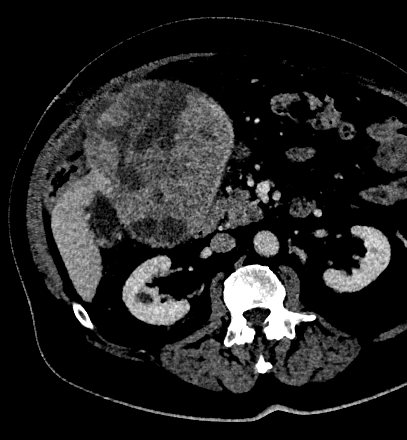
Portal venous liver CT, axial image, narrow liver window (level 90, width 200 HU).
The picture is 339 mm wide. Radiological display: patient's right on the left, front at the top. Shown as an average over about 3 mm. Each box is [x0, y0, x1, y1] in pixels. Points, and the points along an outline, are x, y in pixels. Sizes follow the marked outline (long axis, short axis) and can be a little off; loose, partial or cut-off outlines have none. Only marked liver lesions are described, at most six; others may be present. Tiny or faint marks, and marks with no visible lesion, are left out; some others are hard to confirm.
FINDINGS: Hypoattenuating lesion in the liver, subcapsular, about 13.9 x 11.7 cm. Its attenuation is about 55 HU; the adjacent liver is about 100 HU. It enhances only in part, measuring from about 15 to 85 HU. Its edge follows 147,80 176,81 182,86 200,90 220,107 230,134 225,164 199,221 184,238 167,245 151,245 139,241 116,217 97,179 92,162 94,143 90,140 86,127 87,113 95,105 102,100 117,104 127,93.
Summary: Hypoattenuating lesion in the liver, 13.9 cm on this slice.